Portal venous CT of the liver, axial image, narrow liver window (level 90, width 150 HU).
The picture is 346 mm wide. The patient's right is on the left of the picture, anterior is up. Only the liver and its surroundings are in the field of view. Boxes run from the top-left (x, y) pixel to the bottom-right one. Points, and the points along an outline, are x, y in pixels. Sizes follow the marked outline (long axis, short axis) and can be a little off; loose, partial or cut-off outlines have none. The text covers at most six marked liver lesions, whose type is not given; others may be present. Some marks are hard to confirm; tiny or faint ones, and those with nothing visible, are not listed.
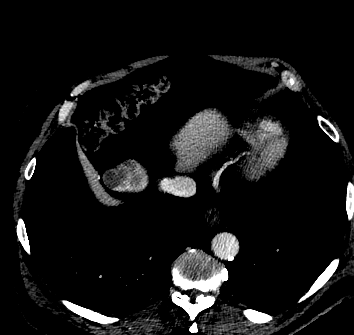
A hypoattenuating mass lesion is seen in the liver, subcapsular. It is larger on the slices below. It measures about 65 HU against about 95 HU in the liver around it. It lies at (116, 178).